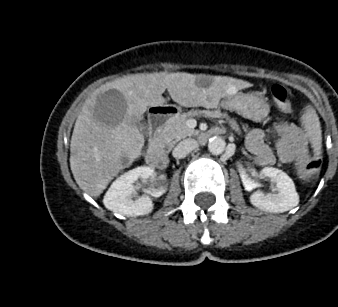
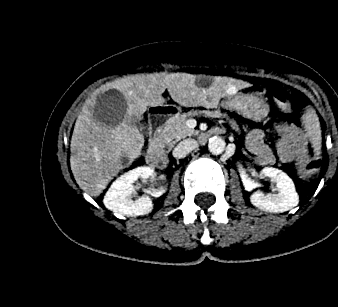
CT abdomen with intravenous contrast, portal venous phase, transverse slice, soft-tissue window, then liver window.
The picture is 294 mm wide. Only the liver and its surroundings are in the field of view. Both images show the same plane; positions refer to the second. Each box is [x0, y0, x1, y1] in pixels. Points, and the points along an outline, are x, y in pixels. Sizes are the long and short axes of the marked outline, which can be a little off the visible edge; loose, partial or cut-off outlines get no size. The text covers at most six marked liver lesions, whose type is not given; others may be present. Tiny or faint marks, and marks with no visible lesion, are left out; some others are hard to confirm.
This slice shows at least four marked liver lesions. (1) Round hypoattenuating, poorly enhancing lesion, 34 by 34 mm, in the right hepatic lobe, toward the front, within [90, 89, 127, 127]. (2) Poorly enhancing, hypoattenuating lesion, 16 by 13 mm, in the left liver lobe, subcapsular, within [195, 74, 212, 88]. (3) Hypoattenuating lesion, 9 mm, in the right liver lobe, abutting the liver capsule, within [120, 156, 129, 165]. (4) Hyperattenuating lesion, 9 by 6 mm, in the left liver lobe, within [227, 88, 236, 93]. Lesion 4 is too small to characterize. Lesion 1 measures about 45 HU against about 95 HU in the liver around it.